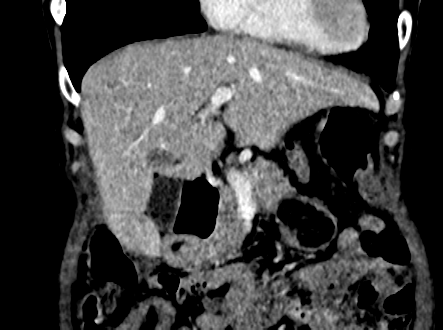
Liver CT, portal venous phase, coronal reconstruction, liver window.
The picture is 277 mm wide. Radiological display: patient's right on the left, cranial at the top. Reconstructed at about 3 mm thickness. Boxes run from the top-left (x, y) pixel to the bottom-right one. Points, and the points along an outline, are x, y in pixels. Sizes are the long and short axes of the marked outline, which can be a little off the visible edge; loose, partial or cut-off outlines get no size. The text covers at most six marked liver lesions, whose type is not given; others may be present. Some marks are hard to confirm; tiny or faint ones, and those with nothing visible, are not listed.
Ovoid hypoattenuating focal lesion in the liver, about 21 x 12 mm. It measures about 70 HU against about 100 HU in the liver around it. Location on the image: (147, 149) to (180, 167).